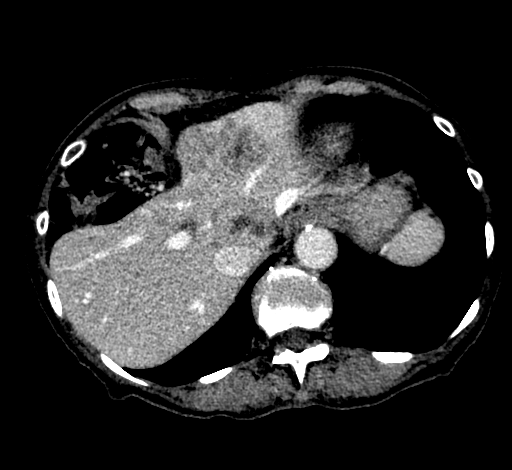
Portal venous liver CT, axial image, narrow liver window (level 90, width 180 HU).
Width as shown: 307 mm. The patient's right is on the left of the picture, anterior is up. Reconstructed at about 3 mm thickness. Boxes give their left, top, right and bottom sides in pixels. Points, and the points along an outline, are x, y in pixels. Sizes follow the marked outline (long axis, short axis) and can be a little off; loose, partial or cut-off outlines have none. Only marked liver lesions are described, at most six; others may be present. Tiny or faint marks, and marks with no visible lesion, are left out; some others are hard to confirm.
{"findings": "Two marked liver lesions are seen on this slice. (1) 5.2 x 3.3 cm ovoid hypoattenuating mass lesion in the liver, within left=182, top=119, right=268, bottom=177. (2) Hypoattenuating focal lesion in the liver, at (250, 225).", "appearance": "Lesion 1's attenuation is about 95 HU; the adjacent liver is about 115 HU.", "impression": "Two liver lesions, the largest 5.2 cm on this slice."}